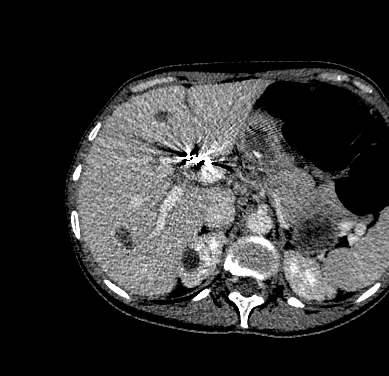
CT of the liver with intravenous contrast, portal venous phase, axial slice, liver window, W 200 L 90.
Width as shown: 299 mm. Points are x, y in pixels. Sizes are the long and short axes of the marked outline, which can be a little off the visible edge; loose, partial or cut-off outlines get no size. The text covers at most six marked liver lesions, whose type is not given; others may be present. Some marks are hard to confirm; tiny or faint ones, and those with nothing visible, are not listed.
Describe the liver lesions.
This slice shows at least two marked liver lesions. (1) Oval hypoattenuating, poorly enhancing lesion, 1.8 x 1.2 cm, in the right lobe, posteriorly, at (123, 236). (2) Round poorly enhancing, hypoattenuating focal lesion, 1.0 x 1.0 cm, in the liver, at (161, 116).
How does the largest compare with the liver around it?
Lesion 1's attenuation is about 50 HU; the adjacent liver is about 100 HU.